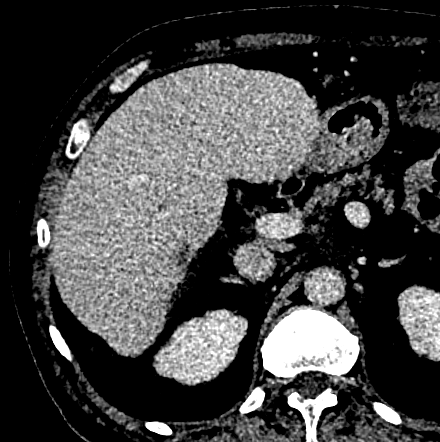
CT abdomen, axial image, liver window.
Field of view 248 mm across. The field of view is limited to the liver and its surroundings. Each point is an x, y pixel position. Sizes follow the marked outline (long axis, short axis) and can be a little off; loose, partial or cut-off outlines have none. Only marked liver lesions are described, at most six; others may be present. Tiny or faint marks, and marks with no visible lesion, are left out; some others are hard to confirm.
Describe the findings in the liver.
There is a hypoattenuating lesion in the right lobe. It is larger on the slices above.
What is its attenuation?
Its attenuation is about 40 HU; the adjacent liver is about 90 HU.
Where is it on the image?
Location on the image: (185, 253).